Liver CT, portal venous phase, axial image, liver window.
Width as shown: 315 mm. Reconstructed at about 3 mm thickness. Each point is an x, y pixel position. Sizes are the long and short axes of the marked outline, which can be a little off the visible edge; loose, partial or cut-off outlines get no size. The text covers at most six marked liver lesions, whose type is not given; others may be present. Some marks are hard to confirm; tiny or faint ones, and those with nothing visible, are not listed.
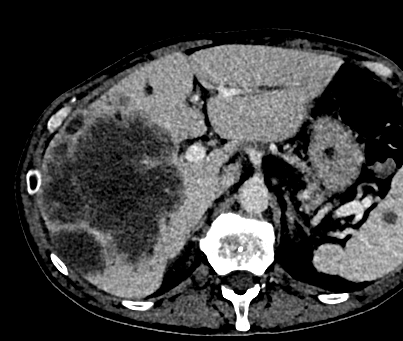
On this image: This slice shows at least two marked liver lesions. (1) 13.5 x 11.0 cm hypoattenuating, poorly enhancing mass mostly in the right hepatic lobe, at (115, 176). (2) Hypoattenuating focal lesion, 0.8 cm, in the liver, at (148, 89). Lesion 1 measures about 35 HU against about 90 HU in the liver around it.
Impression: Multiple liver lesions, up to 13.5 cm here.